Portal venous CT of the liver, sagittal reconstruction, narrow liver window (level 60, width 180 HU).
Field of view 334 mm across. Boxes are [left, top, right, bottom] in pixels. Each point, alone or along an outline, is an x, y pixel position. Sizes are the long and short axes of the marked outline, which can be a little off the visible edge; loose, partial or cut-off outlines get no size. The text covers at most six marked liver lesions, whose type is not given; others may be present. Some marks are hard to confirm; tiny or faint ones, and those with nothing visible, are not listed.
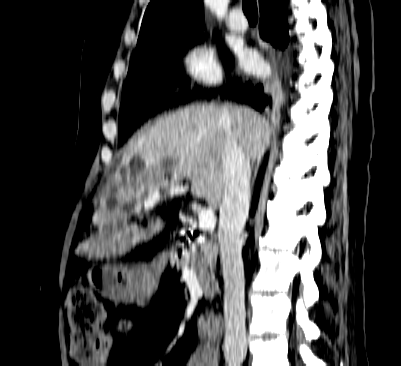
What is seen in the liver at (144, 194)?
Hypoattenuating lesion in the left lobe.
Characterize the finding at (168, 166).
Poorly enhancing, hypoattenuating focal lesion in the left lobe. It measures about 40 HU against about 85 HU in the liver around it.
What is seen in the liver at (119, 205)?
Large hypoattenuating mass in the left lobe. It is hypoattenuating to the liver parenchyma by about 20 HU (50 versus 70 HU). It is partially enhancing, ranging from about 20 to 80 HU. It may consist of adjoining lesions.